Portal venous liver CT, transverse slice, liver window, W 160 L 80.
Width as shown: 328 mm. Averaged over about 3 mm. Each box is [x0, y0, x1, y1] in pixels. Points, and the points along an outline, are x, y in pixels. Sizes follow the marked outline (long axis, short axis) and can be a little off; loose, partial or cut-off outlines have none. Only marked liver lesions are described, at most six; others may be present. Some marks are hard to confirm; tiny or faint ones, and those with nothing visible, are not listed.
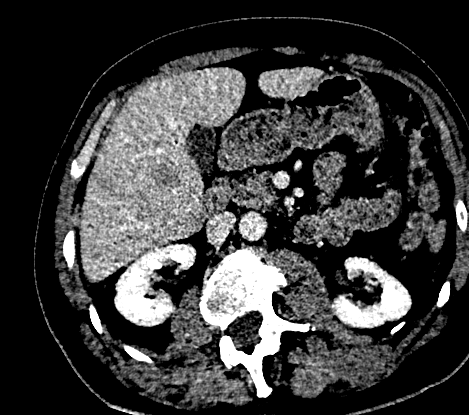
{"findings": "This slice shows at least two marked areas that join into one lesion outside it. (1a) 22 x 17 mm ovoid hypoattenuating part in the liver, outline 160,163 166,163 177,172 179,178 178,183 169,187 157,185 154,182 150,177 150,171 153,167. (1b) Faintly hypoattenuating part, in the right liver lobe, at (105, 182).", "appearance": "Part 1a's attenuation is about 75 HU; the adjacent liver is about 100 HU."}